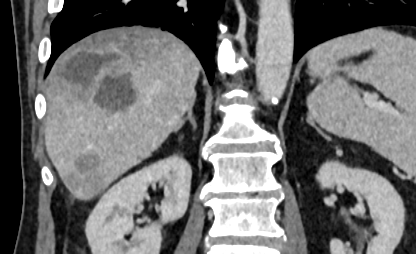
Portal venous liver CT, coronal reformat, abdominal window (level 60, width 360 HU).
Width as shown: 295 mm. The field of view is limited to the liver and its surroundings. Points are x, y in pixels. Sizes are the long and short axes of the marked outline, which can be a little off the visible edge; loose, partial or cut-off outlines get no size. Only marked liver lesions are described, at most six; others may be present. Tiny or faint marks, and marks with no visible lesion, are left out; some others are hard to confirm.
This plane shows two marked liver lesions. (1) Large lobulated hypoattenuating lesion, in the right hepatic lobe, subcapsular, at (93, 71). (2) Hypoattenuating lesion in the right liver lobe, abutting the liver capsule, at (87, 180). Only its margin lies in this plane. Lesion 1's attenuation is about 45 HU; the adjacent liver is about 105 HU. It is partially enhancing, ranging from about 15 to 85 HU. Its outline is notched, as when neighboring lesions touch.